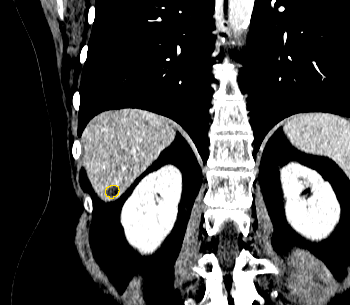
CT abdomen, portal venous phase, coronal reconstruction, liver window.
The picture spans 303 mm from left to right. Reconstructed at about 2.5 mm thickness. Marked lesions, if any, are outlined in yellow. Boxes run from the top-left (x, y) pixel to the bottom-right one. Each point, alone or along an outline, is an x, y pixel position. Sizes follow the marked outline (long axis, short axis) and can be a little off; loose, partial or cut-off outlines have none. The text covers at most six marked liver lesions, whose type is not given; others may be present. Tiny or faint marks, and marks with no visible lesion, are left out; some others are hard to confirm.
FINDINGS: There is a hypoattenuating focal lesion in the right lobe, measuring about 11 x 9 mm. It is hypoattenuating to the liver parenchyma by about 65 HU (20 versus 85 HU). It is well defined.
Impression: Hypoattenuating focal lesion in the right lobe, up to 1.1 cm here.